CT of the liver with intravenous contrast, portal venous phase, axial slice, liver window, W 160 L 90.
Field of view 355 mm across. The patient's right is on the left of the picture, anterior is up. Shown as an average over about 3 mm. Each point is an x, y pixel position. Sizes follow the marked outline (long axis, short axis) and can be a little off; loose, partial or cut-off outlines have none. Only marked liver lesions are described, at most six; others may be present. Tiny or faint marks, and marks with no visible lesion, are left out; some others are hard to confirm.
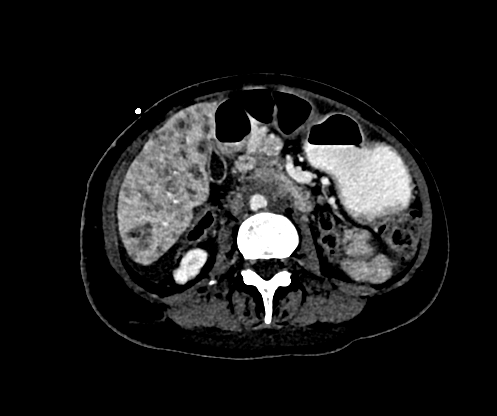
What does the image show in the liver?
This slice shows two marked areas that join into one lesion outside it. (1a) Heterogeneously enhancing part mainly in the right lobe, at (180, 150). This slice passes near its lower end. (1b) Hypoattenuating part, in the right hepatic lobe, at (139, 239). It is larger on the slices above.
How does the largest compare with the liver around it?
Part 1a ranges from about 55 to 115 HU.